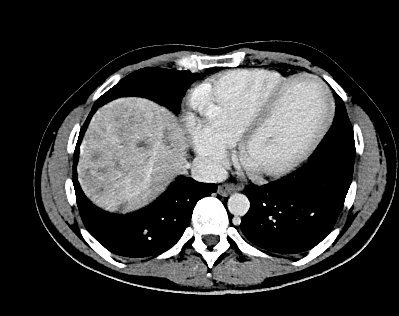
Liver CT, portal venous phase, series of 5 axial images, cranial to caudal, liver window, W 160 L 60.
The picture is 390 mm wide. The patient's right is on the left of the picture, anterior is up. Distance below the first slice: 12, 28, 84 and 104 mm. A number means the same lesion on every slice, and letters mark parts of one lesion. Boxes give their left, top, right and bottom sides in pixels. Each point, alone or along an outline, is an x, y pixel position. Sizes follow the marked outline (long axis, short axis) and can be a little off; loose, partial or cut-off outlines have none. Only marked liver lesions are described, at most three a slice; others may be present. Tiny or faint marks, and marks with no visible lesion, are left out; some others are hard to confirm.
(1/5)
(1) A mass is seen mostly in the right hepatic lobe; it measures about 11.1 x 8.3 cm on this slice. Location on the image: left=77, top=98, right=182, bottom=205.
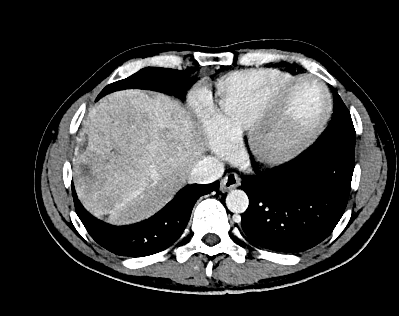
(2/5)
(1) This slice shows a nearly isoattenuating lesion mainly in the right lobe, subcapsular, about 12.3 x 7.6 cm. It measures about 85 HU against about 90 HU in the liver around it. Position: left=75, top=91, right=154, bottom=210.
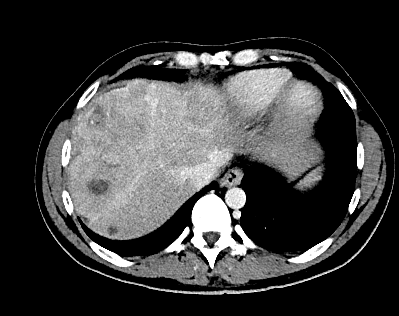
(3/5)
This slice shows at least two marked liver lesions. (1) 13.2 x 8.1 cm nearly isoattenuating mass mainly in the right lobe, within left=73, top=85, right=154, bottom=210. (2) Round hypoattenuating lesion, 1.0 x 0.9 cm, in the right hepatic lobe, within left=108, top=226, right=117, bottom=234. Lesion 1's attenuation is about 80 HU; the adjacent liver is about 85 HU.
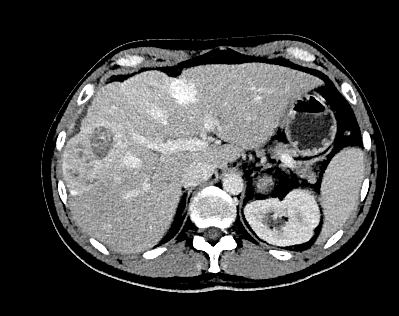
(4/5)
Two focal liver lesions are marked on this slice. (1) Large oval mass lesion with heterogeneous contrast enhancement in the right lobe, at (87, 154). This slice passes near its lower end. (3) Ovoid hyperattenuating lesion mostly in the left hepatic lobe, at (179, 89). This slice passes near its lower end.
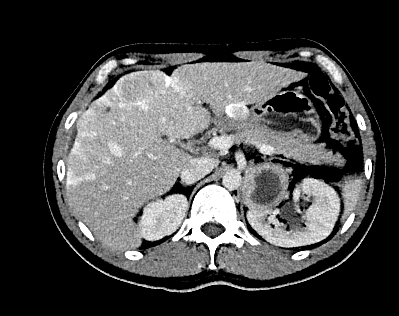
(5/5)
This slice shows at least two marked liver lesions. (4) Mass in the liver, at (131, 88). (5) Hyperattenuating lesion, 2.0 x 1.7 cm, in the left liver lobe, within left=229, top=102, right=248, bottom=118.
IMPRESSION: These slices show five marked liver lesions in both lobes.